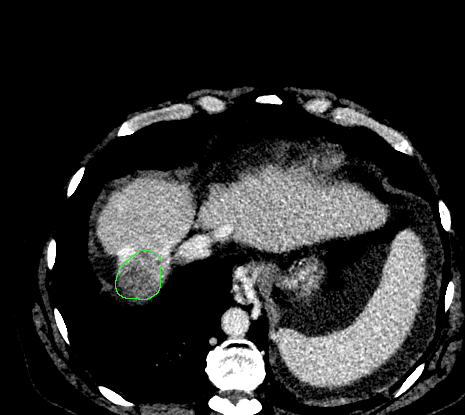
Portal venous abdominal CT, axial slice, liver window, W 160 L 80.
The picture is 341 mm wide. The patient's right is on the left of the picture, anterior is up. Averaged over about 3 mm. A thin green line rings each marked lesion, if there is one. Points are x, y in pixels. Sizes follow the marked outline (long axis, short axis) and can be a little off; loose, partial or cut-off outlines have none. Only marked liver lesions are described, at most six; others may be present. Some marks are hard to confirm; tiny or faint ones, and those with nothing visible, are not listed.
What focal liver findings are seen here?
Hypoattenuating lesion mainly in the right lobe, about 40 x 32 mm.
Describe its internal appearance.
It is hypoattenuating to the liver parenchyma by about 35 HU (70 versus 105 HU).